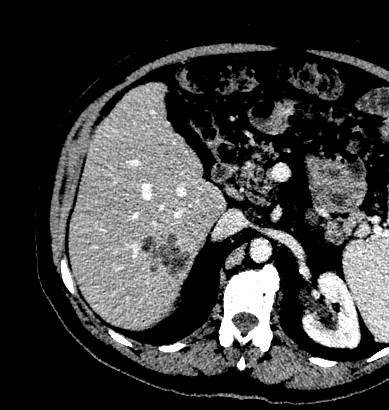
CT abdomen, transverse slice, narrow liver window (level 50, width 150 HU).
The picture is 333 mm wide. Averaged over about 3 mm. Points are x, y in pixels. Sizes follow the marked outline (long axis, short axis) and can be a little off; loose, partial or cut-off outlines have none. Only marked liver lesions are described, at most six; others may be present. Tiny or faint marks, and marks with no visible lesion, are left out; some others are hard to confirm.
FINDINGS: A hypoattenuating mass is seen in the right hepatic lobe; it measures about 43 x 36 mm overall on this slice. It measures about 35 HU against about 70 HU in the liver around it. Its outline is notched, as when neighboring lesions touch.
Summary: Hypoattenuating mass, 4.3 cm, in the right hepatic lobe.